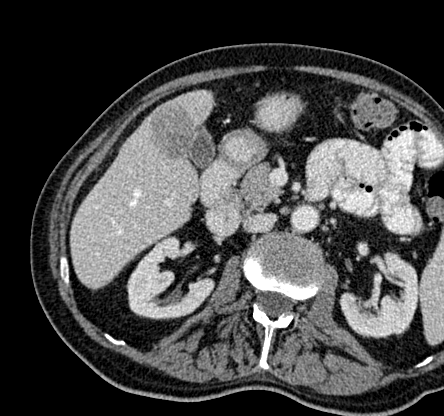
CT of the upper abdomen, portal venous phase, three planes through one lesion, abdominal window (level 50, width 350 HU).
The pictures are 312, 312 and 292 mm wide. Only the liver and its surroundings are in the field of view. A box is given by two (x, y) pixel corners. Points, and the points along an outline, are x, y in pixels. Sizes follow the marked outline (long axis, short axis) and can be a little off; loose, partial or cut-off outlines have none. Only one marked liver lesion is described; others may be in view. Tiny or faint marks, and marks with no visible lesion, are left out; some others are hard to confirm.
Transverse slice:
Hypoattenuating mass in the liver, about 3.9 x 3.0 cm. Its attenuation is about 70 HU; the adjacent liver is about 115 HU. Location on the image: (150, 104)-(193, 158).
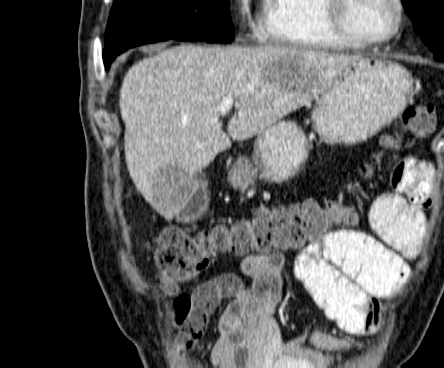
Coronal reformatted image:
3.6 x 3.2 cm. Location on the image: (150, 162)-(193, 209).
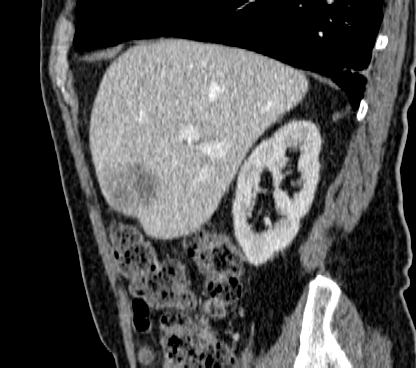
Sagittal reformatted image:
3.9 x 3.4 cm. Position: (104, 162)-(158, 209).
IMPRESSION: The lesion spans 32 mm transverse, 39 mm anteroposterior and 34 mm craniocaudal, volume about 21 mL.